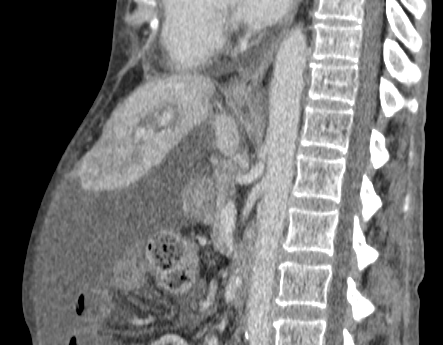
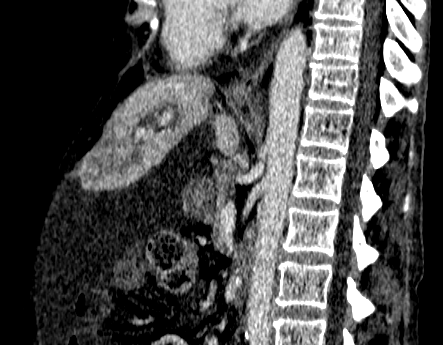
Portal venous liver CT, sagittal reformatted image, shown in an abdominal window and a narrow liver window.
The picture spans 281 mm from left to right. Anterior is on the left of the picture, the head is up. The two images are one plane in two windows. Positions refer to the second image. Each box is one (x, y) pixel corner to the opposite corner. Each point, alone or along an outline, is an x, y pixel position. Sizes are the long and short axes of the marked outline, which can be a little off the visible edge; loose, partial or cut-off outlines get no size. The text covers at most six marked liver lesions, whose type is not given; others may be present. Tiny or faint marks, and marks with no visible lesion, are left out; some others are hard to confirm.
On this image: Oval hypoattenuating mass in the left lobe, about 35 by 24 mm. It is hypoattenuating to the liver parenchyma by about 20 HU (80 versus 100 HU). Its outline runs through 122,132 126,132 134,144 139,148 142,156 140,163 135,164 124,171 101,172 97,169 91,168 88,163 90,154 94,152 106,137 116,136.
Impression: Oval hypoattenuating mass in the left lobe, up to 3.5 cm here.